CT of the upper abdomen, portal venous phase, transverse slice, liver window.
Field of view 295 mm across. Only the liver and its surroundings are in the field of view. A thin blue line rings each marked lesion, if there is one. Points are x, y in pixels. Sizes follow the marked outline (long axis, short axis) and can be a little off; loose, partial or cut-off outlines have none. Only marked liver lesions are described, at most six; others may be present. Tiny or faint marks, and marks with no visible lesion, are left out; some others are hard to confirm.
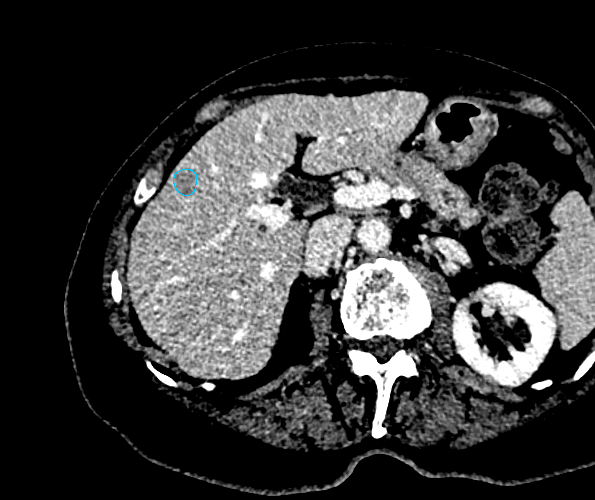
- Findings: Round hypoattenuating lesion in the right liver lobe, about 13 x 11 mm.
- Appearance: It measures about 100 HU against about 125 HU in the liver around it.
- Impression: Round hypoattenuating lesion in the right liver lobe, 1.3 cm on this slice.